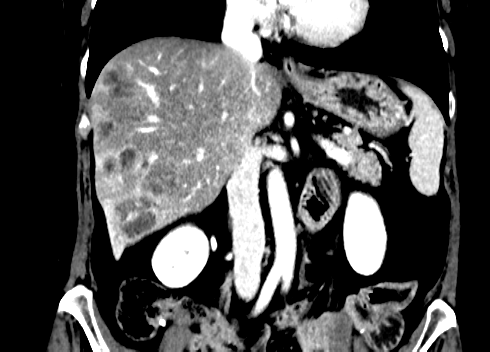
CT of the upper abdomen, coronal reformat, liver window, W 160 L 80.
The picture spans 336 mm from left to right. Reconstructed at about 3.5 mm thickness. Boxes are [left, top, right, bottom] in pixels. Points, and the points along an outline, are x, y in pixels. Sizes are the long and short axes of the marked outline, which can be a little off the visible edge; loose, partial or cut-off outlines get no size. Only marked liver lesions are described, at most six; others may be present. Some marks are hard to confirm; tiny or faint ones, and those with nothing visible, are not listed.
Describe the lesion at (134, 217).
Large hypoattenuating lesion in the right hepatic lobe. It measures about 80 HU against about 100 HU in the liver around it. It is heterogeneous, ranging from about 55 to 115 HU. Its outline is notched, as when neighboring lesions touch.
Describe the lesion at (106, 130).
Round hypoattenuating lesion in the right lobe. This plane passes near its edge. It measures about 60 HU against about 95 HU in the liver around it.
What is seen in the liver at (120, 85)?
Hypoattenuating focal lesion in the right hepatic lobe, about 24 by 17 mm. It is hypoattenuating to the liver parenchyma by about 25 HU (65 versus 90 HU).